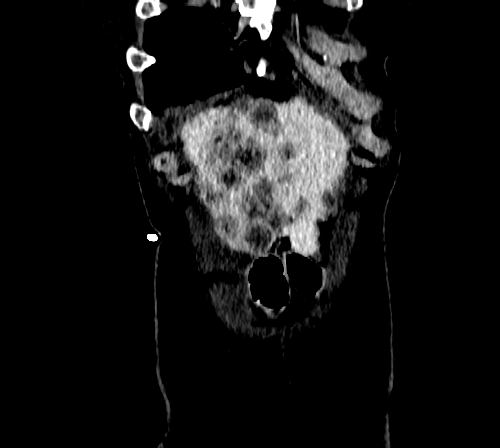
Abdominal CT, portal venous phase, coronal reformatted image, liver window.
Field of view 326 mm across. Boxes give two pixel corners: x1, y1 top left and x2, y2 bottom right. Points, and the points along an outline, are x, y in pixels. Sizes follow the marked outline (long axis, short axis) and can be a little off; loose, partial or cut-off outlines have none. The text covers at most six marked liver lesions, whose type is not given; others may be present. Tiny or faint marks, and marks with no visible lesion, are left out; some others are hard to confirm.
On this image: This plane shows at least four marked areas, which belong to at least two liver lesions. (1a) Large hypoattenuating part, in the left liver lobe, at (261, 170). (1b) Hypoattenuating part, 10 x 9 mm, in the liver, outline 210,189 217,191 219,195 218,199 214,201 213,204 209,204 209,202 205,199 205,195. (1c) Hypoattenuating part in the liver, at (226, 226). (2) Hypoattenuating lesion in the left liver lobe, at (329, 201). Only its margin lies in this plane. Part 1a measures about 105 HU against about 145 HU in the liver around it. It shows heterogeneous contrast enhancement, from about 60 to 150 HU. It could be a cluster of lesions or two adjacent lesions that have merged.
Impression: Multiple liver lesions. All are hypoattenuating to the liver.